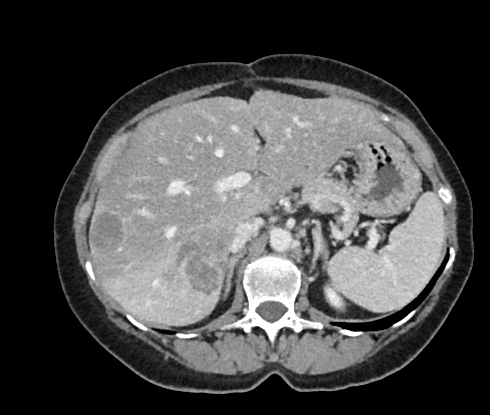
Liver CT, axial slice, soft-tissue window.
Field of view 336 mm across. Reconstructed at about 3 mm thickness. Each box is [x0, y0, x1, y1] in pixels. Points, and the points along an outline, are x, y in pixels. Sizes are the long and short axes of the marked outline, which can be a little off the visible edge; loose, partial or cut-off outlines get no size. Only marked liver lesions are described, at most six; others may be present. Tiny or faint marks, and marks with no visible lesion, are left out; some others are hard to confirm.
- Findings: This slice shows three marked areas, which belong to two liver lesions. (1a) 47 x 35 mm oval hypoattenuating part mainly in the right lobe, within [176, 229, 231, 294]. (2) 28 x 23 mm hypoattenuating lesion in the right hepatic lobe, subcapsular, within [90, 212, 123, 252]. (1b) Hypoattenuating part, in the right lobe, toward the back, at (170, 276).
- Appearance: Part 1a's attenuation is about 80 HU; the adjacent liver is about 110 HU. Its attenuation is heterogeneous, from about 50 to 115 HU.
- Impression: Multiple liver lesions in the right lobe, up to 4.7 cm here. All are hypoattenuating to the liver.